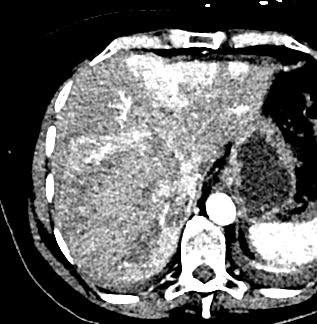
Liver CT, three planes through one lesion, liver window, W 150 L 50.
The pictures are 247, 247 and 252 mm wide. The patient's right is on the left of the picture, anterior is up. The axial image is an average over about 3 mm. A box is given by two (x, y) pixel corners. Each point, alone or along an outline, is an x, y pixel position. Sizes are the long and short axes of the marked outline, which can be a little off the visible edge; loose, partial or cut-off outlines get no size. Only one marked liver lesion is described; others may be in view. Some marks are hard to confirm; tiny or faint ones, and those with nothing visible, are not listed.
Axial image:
Large heterogeneous lesion mostly in the right hepatic lobe. Position: (122, 206).
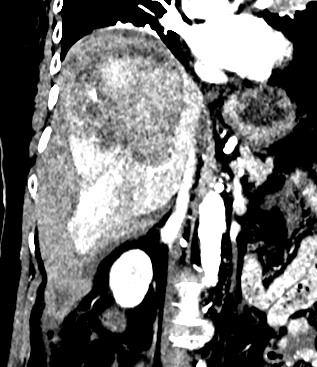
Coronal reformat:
Position: (120, 104).
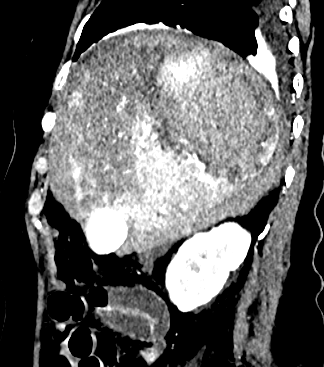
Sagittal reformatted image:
Location on the image: (207, 110).
IMPRESSION: Large heterogeneous lesion mostly in the right hepatic lobe.